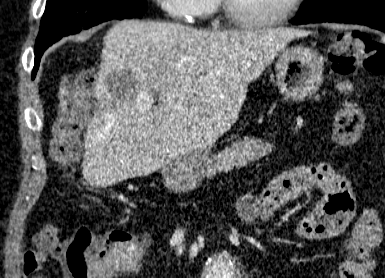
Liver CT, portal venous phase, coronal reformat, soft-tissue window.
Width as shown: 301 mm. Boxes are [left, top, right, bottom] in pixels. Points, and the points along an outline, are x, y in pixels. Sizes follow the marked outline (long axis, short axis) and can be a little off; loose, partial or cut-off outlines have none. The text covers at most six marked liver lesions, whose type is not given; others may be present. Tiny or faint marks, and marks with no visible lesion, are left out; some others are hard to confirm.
There is a poorly enhancing, hypoattenuating lesion in the liver, measuring about 26 by 24 mm. It is hypoattenuating to the liver parenchyma by about 55 HU (45 versus 100 HU). Its margin is well defined. Its bounding box is [105, 69, 136, 100].